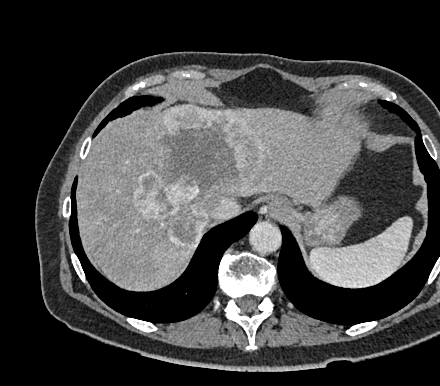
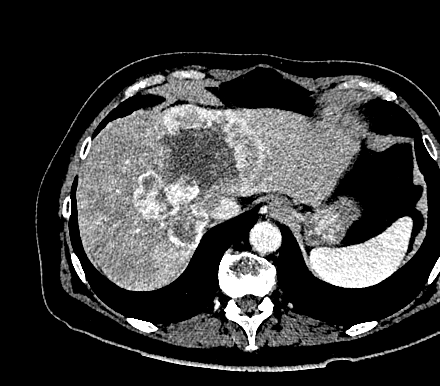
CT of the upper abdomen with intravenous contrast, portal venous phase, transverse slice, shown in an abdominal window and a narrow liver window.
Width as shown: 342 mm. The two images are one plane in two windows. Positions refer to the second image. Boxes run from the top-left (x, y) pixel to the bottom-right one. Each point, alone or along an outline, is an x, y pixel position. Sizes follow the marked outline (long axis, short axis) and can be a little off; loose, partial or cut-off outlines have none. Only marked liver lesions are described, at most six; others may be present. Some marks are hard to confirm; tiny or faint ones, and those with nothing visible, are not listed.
- Findings: This slice shows a large lobulated mass lesion with heterogeneous enhancement in the liver.
- Appearance: It enhances only in part, measuring from about 20 to 125 HU. It could be a cluster of lesions or two adjacent lesions that have merged.
- Position: (204, 154).
- Impression: Large lobulated mass lesion with heterogeneous enhancement in the liver.